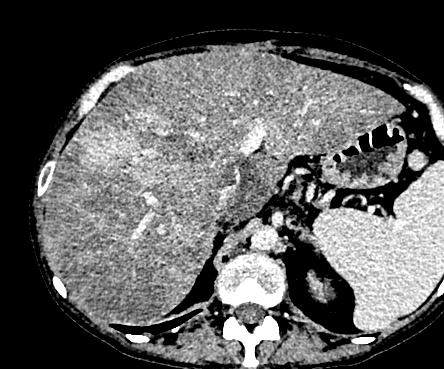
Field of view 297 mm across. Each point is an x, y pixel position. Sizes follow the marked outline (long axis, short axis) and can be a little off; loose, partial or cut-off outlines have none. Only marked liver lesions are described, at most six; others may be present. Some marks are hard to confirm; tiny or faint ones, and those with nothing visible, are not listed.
Liver CT, axial slice, narrow liver window (level 40, width 150 HU).
On this image: This slice shows at least three marked areas, which belong to at least two liver lesions. (1a) Mildly hypoattenuating part in the right hepatic lobe, toward the back, at (143, 307). (1b) Lobulated hypoattenuating part in the liver, at (243, 174). (2) Hypoattenuating lesion in the liver, at (174, 147). Part 1a measures about 35 HU against about 45 HU in the liver around it. Its outline is notched, as when neighboring lesions touch.
IMPRESSION: Multiple liver lesions. All are hypoattenuating to the liver.